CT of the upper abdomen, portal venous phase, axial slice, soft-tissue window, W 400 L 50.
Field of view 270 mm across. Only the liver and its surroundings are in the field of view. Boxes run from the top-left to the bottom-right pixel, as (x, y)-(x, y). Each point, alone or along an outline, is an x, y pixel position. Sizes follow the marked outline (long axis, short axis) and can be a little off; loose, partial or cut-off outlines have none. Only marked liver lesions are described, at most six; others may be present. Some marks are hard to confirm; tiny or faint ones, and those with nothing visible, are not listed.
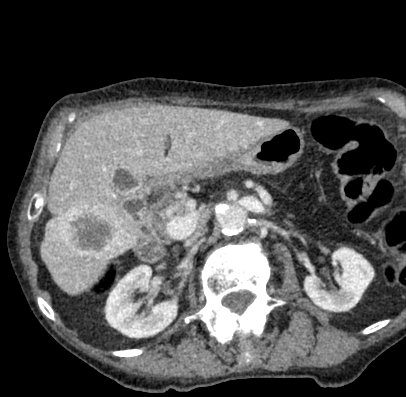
{"findings": "This slice shows a hypoattenuating, poorly enhancing lesion in the right hepatic lobe, about 29 by 22 mm.", "appearance": "Its attenuation is about 55 HU; the adjacent liver is about 145 HU.", "position": "(71, 215)-(112, 249).", "impression": "Hypoattenuating, poorly enhancing lesion in the right hepatic lobe, up to 2.9 cm here."}